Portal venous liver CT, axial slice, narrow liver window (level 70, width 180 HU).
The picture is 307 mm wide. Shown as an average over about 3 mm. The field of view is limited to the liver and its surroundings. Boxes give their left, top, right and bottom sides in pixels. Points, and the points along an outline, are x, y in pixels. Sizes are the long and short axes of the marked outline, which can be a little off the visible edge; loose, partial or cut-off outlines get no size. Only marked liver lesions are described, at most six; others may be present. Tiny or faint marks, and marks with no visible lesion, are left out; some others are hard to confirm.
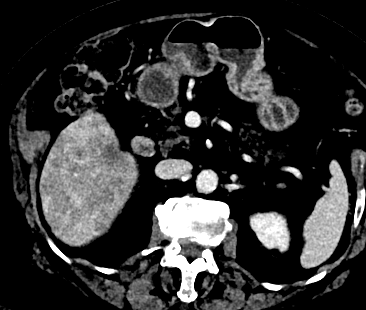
{"findings": "This slice shows at least five marked areas, which belong to at least four liver lesions. (1a) Hypoattenuating part, mostly in the right hepatic lobe, at (104, 149). (2) Hypoattenuating lesion in the right hepatic lobe, toward the back, abutting the liver capsule, at (101, 225). (3) Mildly hypoattenuating lesion in the right liver lobe, at (107, 196). (1b) Hypoattenuating part, in the right hepatic lobe, at (95, 122). (4) Hypoattenuating lesion in the right liver lobe, at (119, 180).", "appearance": "Part 1a measures about 70 HU against about 90 HU in the liver around it.", "impression": "Multiple liver lesions in the right lobe. All are hypoattenuating to the liver."}